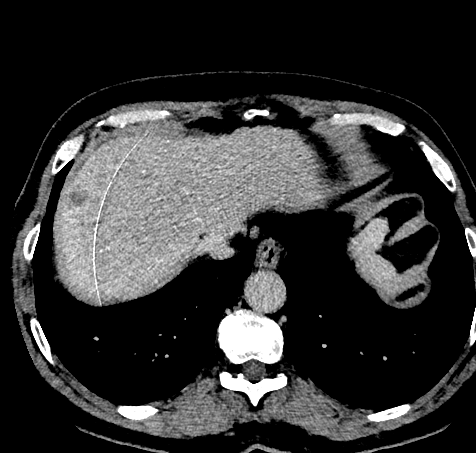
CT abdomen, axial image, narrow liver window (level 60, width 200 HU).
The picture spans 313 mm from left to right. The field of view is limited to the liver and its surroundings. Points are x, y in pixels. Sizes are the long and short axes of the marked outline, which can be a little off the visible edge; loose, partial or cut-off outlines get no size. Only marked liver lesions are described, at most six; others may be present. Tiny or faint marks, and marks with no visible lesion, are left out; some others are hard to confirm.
A round hypoattenuating focal lesion is seen in the right hepatic lobe; it measures about 11 x 10 mm on this slice. It is hypoattenuating to the liver parenchyma by about 35 HU (55 versus 90 HU). Position: (77, 197).